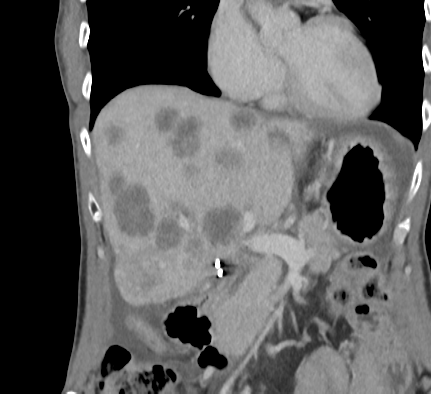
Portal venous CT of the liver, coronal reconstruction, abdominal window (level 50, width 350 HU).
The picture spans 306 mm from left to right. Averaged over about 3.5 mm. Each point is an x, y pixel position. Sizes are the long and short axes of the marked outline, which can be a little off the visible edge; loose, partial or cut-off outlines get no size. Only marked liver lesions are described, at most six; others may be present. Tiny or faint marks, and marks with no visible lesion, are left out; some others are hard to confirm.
FINDINGS: Six marked liver lesions are seen on this plane. (1) Hypoattenuating, poorly enhancing mass, 101 by 38 mm overall, mostly in the right hepatic lobe, at (220, 227). (2) Lobulated poorly enhancing, hypoattenuating mass in the liver, 53 by 28 mm overall, at (183, 132). (3) Rounded poorly enhancing, hypoattenuating lesion, 19 by 16 mm, in the liver, at (242, 120). (4) Ovoid hypoattenuating lesion in the liver, at (227, 158). Only its margin lies in this plane. (5) 16 by 12 mm poorly enhancing, hypoattenuating focal lesion in the liver, at (277, 137). (6) Rounded poorly enhancing, hypoattenuating lesion, 14 by 13 mm, in the right liver lobe, at (114, 134). Lesion 1 is hypoattenuating to the liver parenchyma by about 45 HU (45 versus 90 HU). Its outline is notched, as when neighboring lesions touch.
Summary: Six liver lesions, the largest 10.1 cm on this plane. All are hypoattenuating to the liver.